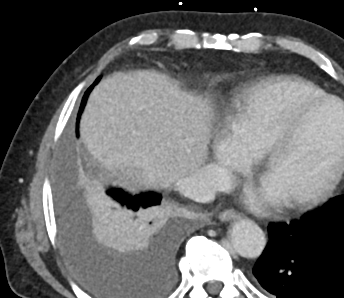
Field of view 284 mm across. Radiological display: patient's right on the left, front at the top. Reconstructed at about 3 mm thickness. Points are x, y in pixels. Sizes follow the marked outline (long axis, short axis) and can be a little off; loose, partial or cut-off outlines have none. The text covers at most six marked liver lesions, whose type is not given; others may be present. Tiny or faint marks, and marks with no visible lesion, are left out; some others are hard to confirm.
CT abdomen, portal venous phase, axial slice, soft-tissue window.
FINDINGS: This slice shows a hypoattenuating lesion mainly in the right lobe, subcapsular. It is larger on the slices below. It is hypoattenuating to the liver parenchyma by about 35 HU (70 versus 105 HU). It lies at (129, 177).
Conclusion: Hypoattenuating lesion mainly in the right lobe on this slice.